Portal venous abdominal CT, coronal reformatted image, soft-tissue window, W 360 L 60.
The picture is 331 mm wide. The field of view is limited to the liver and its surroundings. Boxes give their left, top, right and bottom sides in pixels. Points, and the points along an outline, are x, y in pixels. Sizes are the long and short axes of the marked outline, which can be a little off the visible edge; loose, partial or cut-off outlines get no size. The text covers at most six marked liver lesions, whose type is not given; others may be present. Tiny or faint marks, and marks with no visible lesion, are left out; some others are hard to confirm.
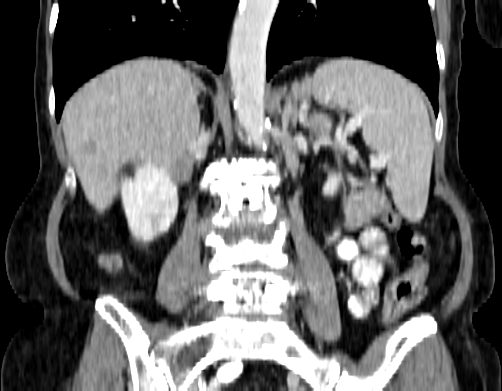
{"findings": "This plane shows two marked liver lesions. (1) Hypoattenuating lesion, in the liver, subcapsular, at (181, 168). This plane passes near its edge. (2) Hypoattenuating focal lesion, 11 x 9 mm, in the right lobe, within left=83, top=141, right=96, bottom=154.", "appearance": "Lesion 1's attenuation is about 80 HU; the adjacent liver is about 120 HU.", "impression": "Multiple liver lesions."}